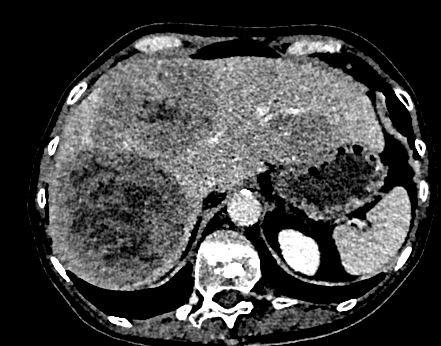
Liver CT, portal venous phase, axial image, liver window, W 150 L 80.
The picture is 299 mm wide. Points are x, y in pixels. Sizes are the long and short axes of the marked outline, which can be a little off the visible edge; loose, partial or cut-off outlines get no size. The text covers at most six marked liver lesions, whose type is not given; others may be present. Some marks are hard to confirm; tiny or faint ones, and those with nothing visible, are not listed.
On this image: This slice shows at least three marked areas, which belong to at least two liver lesions. (1a) 9.6 x 8.3 cm hypoattenuating part mainly in the right lobe, at (126, 214). (1b) 9.2 x 7.0 cm slightly hypoattenuating part in the liver, at (170, 105). (2) Hypoattenuating mass, 4.6 x 3.4 cm, in the left liver lobe, at (309, 135). Part 1a measures about 50 HU against about 90 HU in the liver around it. It enhances only in part, measuring from about 20 to 75 HU.
IMPRESSION: Multiple liver lesions in both lobes, up to 9.6 cm here. All are hypoattenuating to the liver.